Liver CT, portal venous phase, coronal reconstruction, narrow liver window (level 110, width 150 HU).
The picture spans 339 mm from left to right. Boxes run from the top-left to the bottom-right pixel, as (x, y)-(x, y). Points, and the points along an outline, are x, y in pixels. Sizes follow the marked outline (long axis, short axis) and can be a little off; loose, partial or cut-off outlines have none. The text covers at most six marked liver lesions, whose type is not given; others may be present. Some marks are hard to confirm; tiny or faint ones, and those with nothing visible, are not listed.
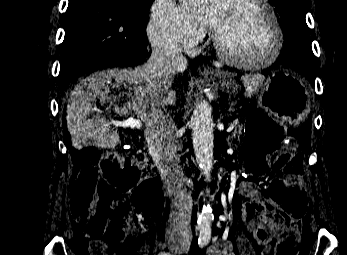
Hypoattenuating lesion in the right lobe. Its attenuation is about 60 HU; the adjacent liver is about 100 HU. Location on the image: (121, 95).